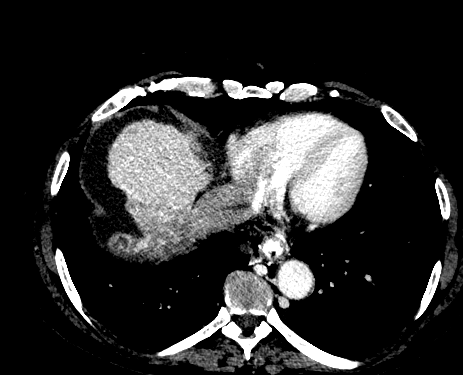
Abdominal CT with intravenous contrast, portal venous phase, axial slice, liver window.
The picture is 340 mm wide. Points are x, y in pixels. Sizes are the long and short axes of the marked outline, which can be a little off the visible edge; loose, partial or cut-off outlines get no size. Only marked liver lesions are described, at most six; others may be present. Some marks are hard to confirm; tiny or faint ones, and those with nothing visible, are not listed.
This slice shows at least two marked areas that join into one lesion outside it. (1a) Large hypoattenuating part in the liver, at (220, 205). (1b) Hypoattenuating part, 2.2 x 1.4 cm, in the right hepatic lobe, at (121, 243). Part 1a's attenuation is about 90 HU; the adjacent liver is about 110 HU. It could be a cluster of lesions or two adjacent lesions that have merged.